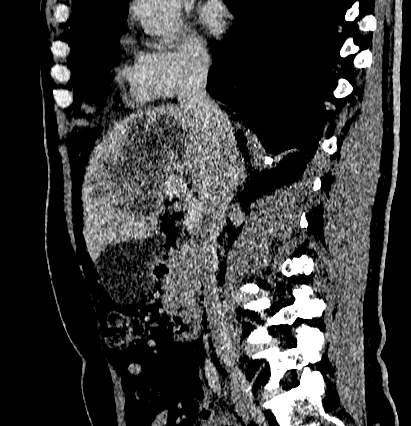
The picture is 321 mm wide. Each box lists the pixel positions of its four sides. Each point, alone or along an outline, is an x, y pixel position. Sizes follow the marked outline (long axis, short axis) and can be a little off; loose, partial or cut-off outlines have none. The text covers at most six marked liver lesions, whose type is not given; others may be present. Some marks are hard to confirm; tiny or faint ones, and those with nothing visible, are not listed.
CT of the liver, sagittal reformatted image, narrow liver window (level 70, width 150 HU).
On this image: Hypoattenuating mass in the liver, about 90 by 62 mm. Its attenuation is about 45 HU; the adjacent liver is about 75 HU. Position: left=88, top=113, right=186, bottom=219.
Impression: Hypoattenuating mass in the liver, 9.0 cm on this plane.